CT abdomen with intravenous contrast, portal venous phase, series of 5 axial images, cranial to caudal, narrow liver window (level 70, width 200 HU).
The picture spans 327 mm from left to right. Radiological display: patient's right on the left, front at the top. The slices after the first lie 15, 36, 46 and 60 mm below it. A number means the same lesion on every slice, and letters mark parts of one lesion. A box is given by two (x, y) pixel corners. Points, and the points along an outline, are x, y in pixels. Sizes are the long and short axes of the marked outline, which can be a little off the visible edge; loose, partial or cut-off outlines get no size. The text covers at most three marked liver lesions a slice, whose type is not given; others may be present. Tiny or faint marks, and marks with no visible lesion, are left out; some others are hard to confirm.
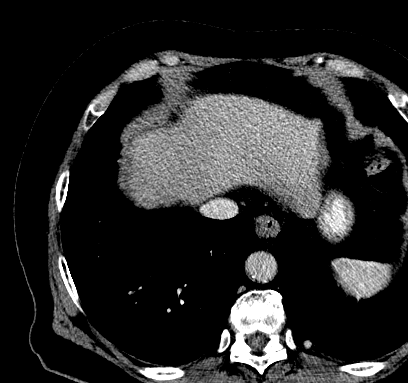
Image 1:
No liver lesion is outlined on this slice.
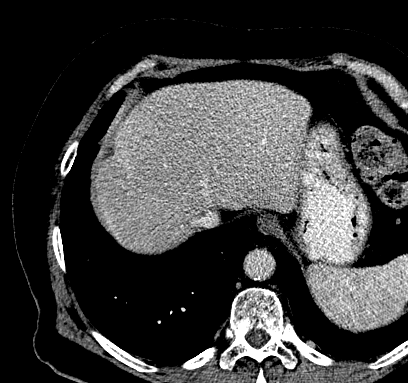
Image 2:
No marked lesion here.
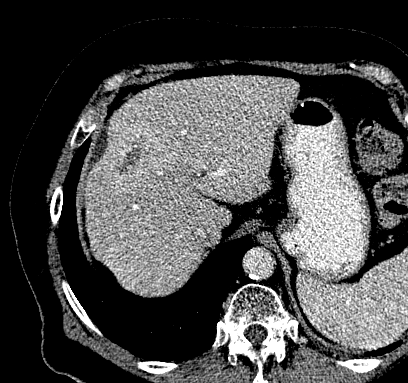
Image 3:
(1) This slice shows a poorly enhancing, hypoattenuating lesion mostly in the right hepatic lobe, about 2.9 x 1.2 cm. Its attenuation is about 55 HU; the adjacent liver is about 100 HU. Its edge follows (139, 143) (142, 145) (143, 148) (136, 165) (125, 172) (121, 173) (119, 172) (116, 169) (118, 163) (127, 152) (130, 151).
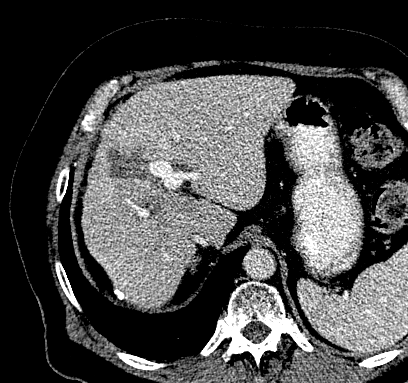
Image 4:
(1) This slice shows a hypoattenuating, poorly enhancing mass lesion mostly in the right hepatic lobe, about 3.7 x 3.2 cm. It measures about 55 HU against about 95 HU in the liver around it. Its bounding box is (106, 145)-(147, 178).
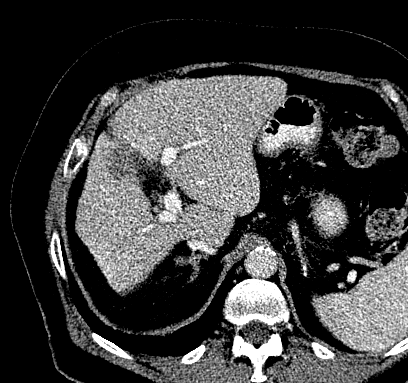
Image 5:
(1) This slice shows a poorly enhancing, hypoattenuating lesion in the right lobe, about 2.8 x 2.5 cm. It is hypoattenuating to the liver parenchyma by about 40 HU (55 versus 95 HU). Location on the image: (105, 147)-(139, 177).
Impression: The scan holds one marked liver lesion in the right lobe. It is 3.7 x 3.0 x 3.4 cm in extent (transverse x anteroposterior x craniocaudal), about 17 mL.